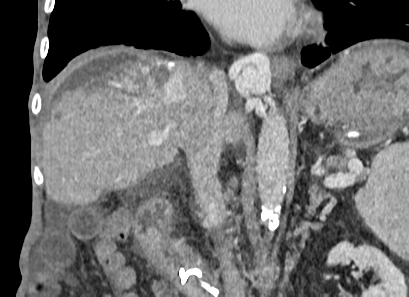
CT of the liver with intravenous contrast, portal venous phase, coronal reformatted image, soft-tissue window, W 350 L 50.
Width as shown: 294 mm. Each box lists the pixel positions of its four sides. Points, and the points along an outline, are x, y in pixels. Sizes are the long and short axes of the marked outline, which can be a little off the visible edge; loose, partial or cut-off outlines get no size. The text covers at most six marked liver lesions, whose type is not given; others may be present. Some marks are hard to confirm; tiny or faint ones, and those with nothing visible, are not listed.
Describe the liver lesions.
There is a lobulated poorly enhancing, hypoattenuating focal lesion in the right lobe.
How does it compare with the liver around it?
It measures about 60 HU against about 95 HU in the liver around it. It could be a cluster of lesions or two adjacent lesions that have merged.
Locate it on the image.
Location on the image: (158, 71).